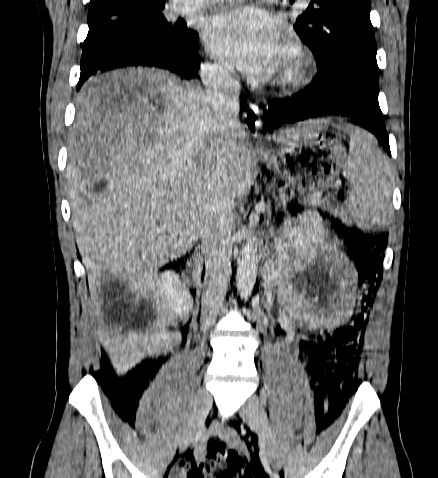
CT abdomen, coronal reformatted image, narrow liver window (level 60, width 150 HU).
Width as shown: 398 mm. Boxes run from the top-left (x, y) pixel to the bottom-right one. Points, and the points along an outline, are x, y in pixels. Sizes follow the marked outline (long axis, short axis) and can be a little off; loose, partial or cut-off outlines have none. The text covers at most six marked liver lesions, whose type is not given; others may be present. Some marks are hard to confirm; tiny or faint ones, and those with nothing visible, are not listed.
At least three marked liver lesions are seen on this plane. (1) Large mildly hypoattenuating lesion in the right hepatic lobe, at (124, 120). (2) 62 x 46 mm hypoattenuating mass lesion in the right lobe, within (97, 275) to (157, 334). (3) Hypoattenuating lesion, in the liver, at (197, 160). Lesion 1 measures about 60 HU against about 75 HU in the liver around it. It could be a cluster of lesions or two adjacent lesions that have merged.